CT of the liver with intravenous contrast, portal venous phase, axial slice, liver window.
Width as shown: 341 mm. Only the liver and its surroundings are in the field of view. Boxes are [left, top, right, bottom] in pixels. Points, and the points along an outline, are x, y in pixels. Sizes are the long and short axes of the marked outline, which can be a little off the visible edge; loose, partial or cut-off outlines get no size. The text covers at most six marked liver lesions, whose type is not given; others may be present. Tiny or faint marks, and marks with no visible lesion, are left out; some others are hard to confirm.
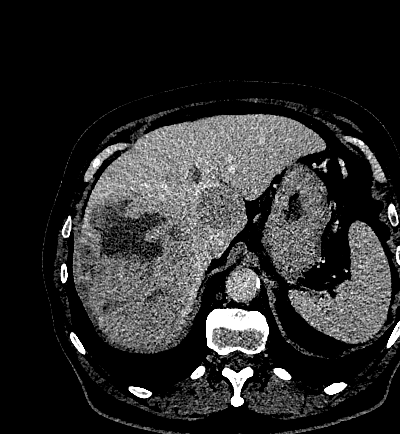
Findings: Three focal liver lesions are marked on this slice. (1) 134 x 98 mm hypoattenuating lesion mainly in the right lobe, subcapsular, outline 123,198 133,200 136,212 157,212 162,215 170,225 180,231 191,253 189,296 184,320 169,342 149,351 124,349 103,335 91,316 84,293 79,248 84,244 85,233 90,224 89,210 105,201. (2) 43 x 38 mm round hypoattenuating mass lesion mainly in the left lobe, outline 215,187 227,188 236,193 240,198 242,204 242,221 239,225 219,229 212,228 201,221 200,215 198,212 200,195 206,189. (3) Ovoid poorly enhancing, hypoattenuating focal lesion, 12 x 8 mm, in the left liver lobe, outline 195,167 200,172 200,177 197,181 193,179 191,172 192,169. Lesion 1's attenuation is about 70 HU; the adjacent liver is about 95 HU. It enhances only in part, measuring from about 20 to 100 HU.
IMPRESSION: Multiple liver lesions in both lobes, up to 13.4 cm here. All are hypoattenuating to the liver.